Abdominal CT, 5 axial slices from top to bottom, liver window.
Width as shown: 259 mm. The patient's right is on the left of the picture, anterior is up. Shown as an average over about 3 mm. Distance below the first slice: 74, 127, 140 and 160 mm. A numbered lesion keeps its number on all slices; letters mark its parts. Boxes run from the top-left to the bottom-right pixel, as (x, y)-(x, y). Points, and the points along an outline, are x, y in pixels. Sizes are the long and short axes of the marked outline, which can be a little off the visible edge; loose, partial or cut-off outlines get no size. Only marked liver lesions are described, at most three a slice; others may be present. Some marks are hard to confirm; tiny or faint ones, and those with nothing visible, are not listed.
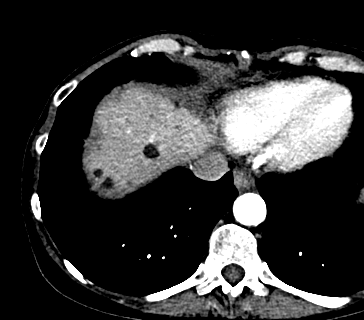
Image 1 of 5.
This slice shows three marked liver lesions. (1) 12 by 11 mm round hypoattenuating lesion in the liver, within (144, 144)-(158, 158). (2) 7 mm hypoattenuating lesion in the right lobe, within (93, 169)-(102, 177). (3) Hypoattenuating lesion, 7 mm, in the right hepatic lobe, within (104, 179)-(111, 187). Lesions 2 and 3 are too small to characterize. Lesion 1's attenuation is about 5 HU; the adjacent liver is about 85 HU. Its margin is well defined.
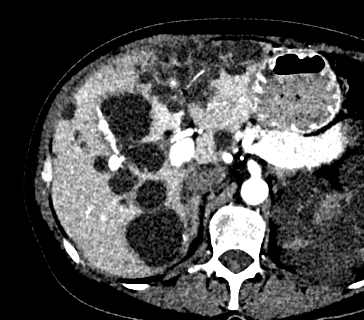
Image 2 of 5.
There are nine marked areas on this slice; they are parts of six liver lesions. (4) Hypoattenuating mass lesion, 90 by 45 mm overall, mostly in the left hepatic lobe, outline (240, 37) (259, 44) (262, 59) (239, 74) (222, 71) (212, 81) (213, 94) (203, 106) (173, 112) (140, 78) (141, 70) (159, 63) (162, 53) (168, 53) (169, 62) (176, 64) (173, 54) (183, 45) (196, 49) (204, 41). (5a) Hypoattenuating part in the right lobe, 76 by 42 mm overall, within (109, 172)-(185, 267). (5b) Rounded hypoattenuating part, 41 by 37 mm, mostly in the right hepatic lobe, within (101, 92)-(151, 149). Lesion 4 is hypoattenuating to the liver parenchyma by about 70 HU (30 versus 100 HU). It is heterogeneous, ranging from about 5 to 70 HU.
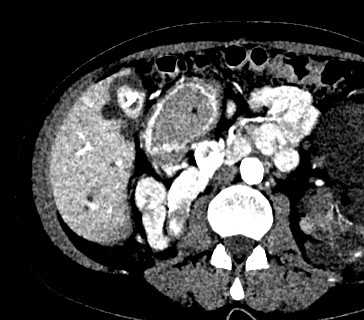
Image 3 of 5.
At least two marked liver lesions are seen on this slice. (6) 17 by 14 mm rounded hypoattenuating lesion in the right hepatic lobe, toward the front, within (102, 101)-(124, 120). (7) 12 by 9 mm hypoattenuating lesion in the right hepatic lobe, within (121, 125)-(134, 141). Lesion 6 is hypoattenuating to the liver parenchyma by about 90 HU (15 versus 105 HU). Its margin is well defined.
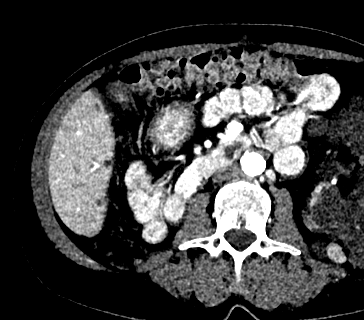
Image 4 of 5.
This slice shows two marked liver lesions. (8) Hypoattenuating lesion, 5 mm, in the right hepatic lobe, within (104, 160)-(110, 166). (9) 5 mm hypoattenuating focal lesion in the right liver lobe, within (96, 200)-(102, 206). Both are too small to characterize.
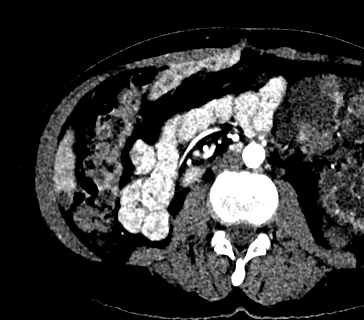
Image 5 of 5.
(10) Focal lesion in the right lobe, about 10 by 7 mm. It lies within (59, 192)-(68, 205).
Summary: More than 15 liver lesions are marked in the scan in both lobes. The largest by volume spans 74 mm transverse, 134 mm anteroposterior and 100 mm craniocaudal, volume about 160 mL.